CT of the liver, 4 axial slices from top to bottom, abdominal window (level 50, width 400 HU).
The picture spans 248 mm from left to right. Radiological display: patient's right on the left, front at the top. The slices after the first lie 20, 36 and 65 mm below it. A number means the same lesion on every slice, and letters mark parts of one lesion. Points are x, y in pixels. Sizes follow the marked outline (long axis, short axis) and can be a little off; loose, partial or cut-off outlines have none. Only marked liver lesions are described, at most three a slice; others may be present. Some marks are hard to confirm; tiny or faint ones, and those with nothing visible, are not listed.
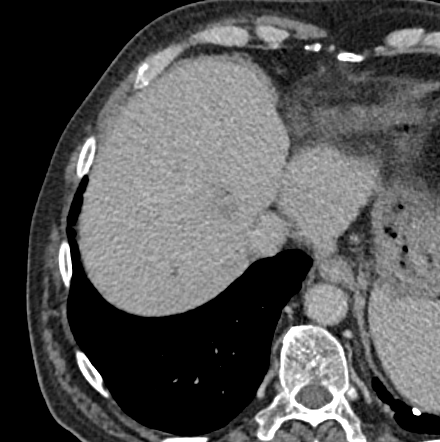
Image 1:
Two marked liver lesions are seen on this slice. (1) Hypoattenuating focal lesion in the liver, at (222, 203). It is larger on the slices below. (2) Hypoattenuating lesion, 4 mm, in the right lobe, at (174, 273). Lesion 2 is too small to characterize. Lesion 1's attenuation is about 70 HU; the adjacent liver is about 95 HU.
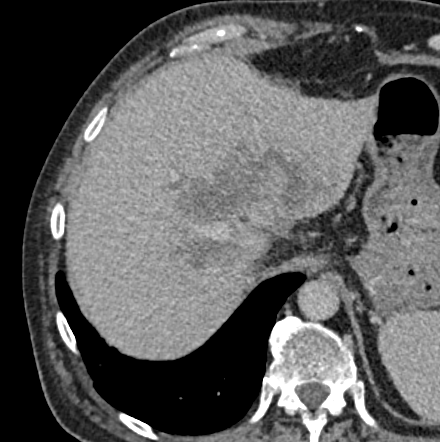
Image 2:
(1) Large lobulated hypoattenuating mass in the liver. It is hypoattenuating to the liver parenchyma by about 30 HU (60 versus 90 HU). Its attenuation is heterogeneous, from about 30 to 100 HU. It lies at (274, 186).
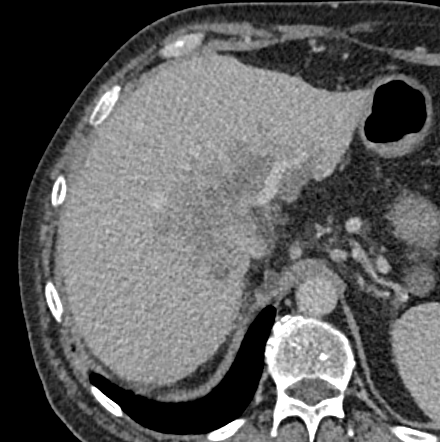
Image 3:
(1) This slice shows a large lobulated hypoattenuating mass in the liver, subcapsular. It is hypoattenuating to the liver parenchyma by about 30 HU (65 versus 95 HU). It is heterogeneous, ranging from about 30 to 110 HU. It lies at (203, 214).
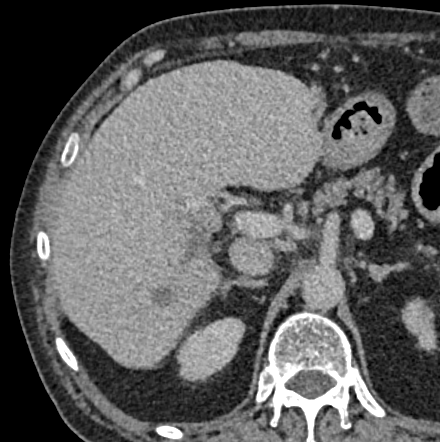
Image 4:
This slice shows two marked liver lesions. (1) Hypoattenuating mass lesion, mostly in the right hepatic lobe, at (194, 251). It is larger on the slices above. (3) 13 x 12 mm round hypoattenuating lesion in the right lobe, posteriorly, at (163, 296). Lesion 1 measures about 50 HU against about 90 HU in the liver around it. It is heterogeneous, ranging from about 20 to 95 HU.
IMPRESSION: The scan holds three marked liver lesions in both lobes.